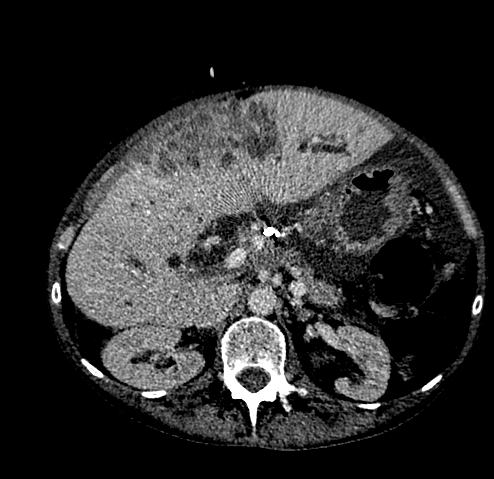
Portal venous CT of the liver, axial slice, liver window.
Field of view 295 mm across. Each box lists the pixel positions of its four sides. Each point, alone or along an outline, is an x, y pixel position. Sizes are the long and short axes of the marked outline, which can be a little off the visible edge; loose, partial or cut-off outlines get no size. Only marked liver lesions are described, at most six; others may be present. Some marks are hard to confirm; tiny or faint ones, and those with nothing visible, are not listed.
{"findings": "This slice shows a large hypoattenuating mass mostly in the left hepatic lobe.", "appearance": "Its attenuation is about 65 HU; the adjacent liver is about 105 HU.", "position": "(217, 133).", "impression": "Large hypoattenuating mass mostly in the left hepatic lobe."}